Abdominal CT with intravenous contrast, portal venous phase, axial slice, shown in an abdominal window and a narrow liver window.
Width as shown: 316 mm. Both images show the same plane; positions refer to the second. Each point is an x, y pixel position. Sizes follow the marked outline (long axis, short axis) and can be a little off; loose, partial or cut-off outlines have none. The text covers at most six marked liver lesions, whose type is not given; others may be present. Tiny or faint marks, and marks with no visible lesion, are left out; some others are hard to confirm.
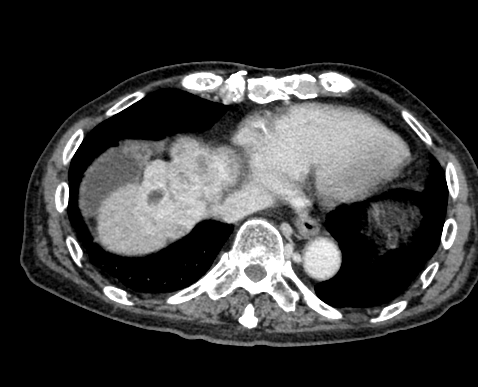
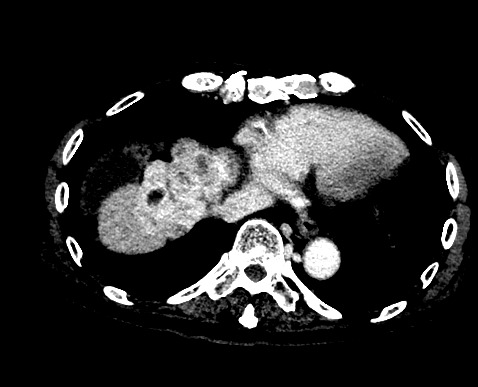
There is a large lobulated mass lesion with heterogeneous contrast enhancement mainly in the right lobe. Its values run from about 80 to 175 HU. Its outline is notched, as when neighboring lesions touch. Location on the image: (181, 186).